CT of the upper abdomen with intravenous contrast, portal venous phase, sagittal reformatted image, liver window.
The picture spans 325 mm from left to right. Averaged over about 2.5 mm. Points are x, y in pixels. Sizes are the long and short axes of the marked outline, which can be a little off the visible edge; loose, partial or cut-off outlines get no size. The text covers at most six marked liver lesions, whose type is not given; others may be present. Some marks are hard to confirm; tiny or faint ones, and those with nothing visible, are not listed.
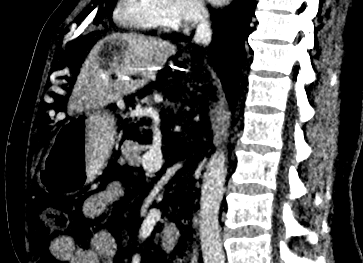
FINDINGS: This plane shows a hypoattenuating, poorly enhancing mass in the liver, about 34 by 24 mm. It is hypoattenuating to the liver parenchyma by about 45 HU (40 versus 85 HU).
Impression: Hypoattenuating, poorly enhancing mass in the liver, up to 3.4 cm here.